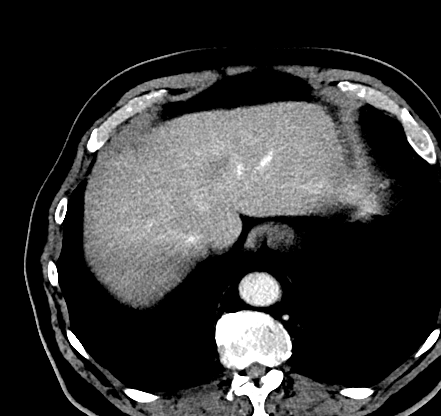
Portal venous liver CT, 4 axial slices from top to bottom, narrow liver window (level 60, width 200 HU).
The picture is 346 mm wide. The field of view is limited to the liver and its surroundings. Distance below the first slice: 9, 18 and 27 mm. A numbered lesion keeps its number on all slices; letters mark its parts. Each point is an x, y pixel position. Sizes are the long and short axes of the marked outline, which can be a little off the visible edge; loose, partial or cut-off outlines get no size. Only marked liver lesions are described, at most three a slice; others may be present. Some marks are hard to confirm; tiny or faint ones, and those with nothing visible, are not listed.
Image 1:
(1) Ovoid hypoattenuating focal lesion in the left lobe, about 2.2 x 1.5 cm. It measures about 70 HU against about 95 HU in the liver around it. It lies at (214, 170).
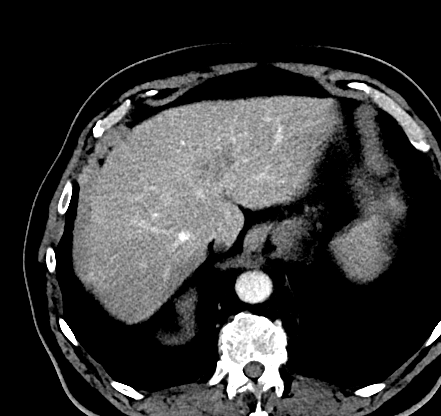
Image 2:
(1) An ovoid hypoattenuating mass is seen in the left hepatic lobe; it measures about 3.4 x 2.0 cm on this slice. It is hypoattenuating to the liver parenchyma by about 20 HU (70 versus 90 HU). Position: (213, 170).
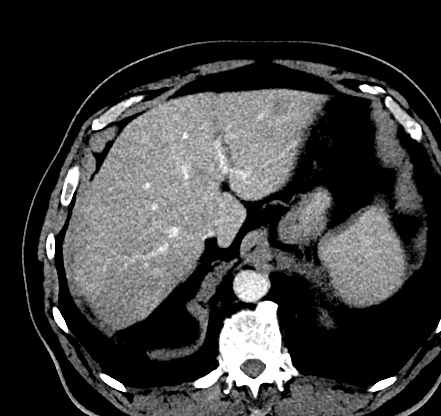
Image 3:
Two focal liver lesions are marked on this slice. (1) Faintly hypoattenuating focal lesion, mostly in the left hepatic lobe, at (201, 174). (2) 1.2 x 0.9 cm ovoid hypoattenuating lesion in the left hepatic lobe, at (278, 109). Lesion 1 is hypoattenuating to the liver parenchyma by about 15 HU (75 versus 90 HU).
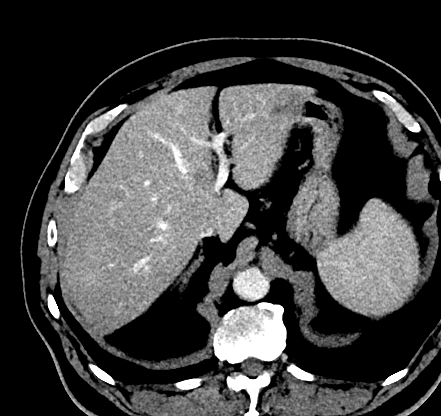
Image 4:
Two focal liver lesions are marked on this slice. (2) Hypoattenuating focal lesion in the left hepatic lobe, at (281, 111). (1) Hypoattenuating lesion, in the left lobe, at (201, 176). It is larger on the slices above. Lesion 2 is hypoattenuating to the liver parenchyma by about 25 HU (50 versus 75 HU).
Conclusion: These slices show two marked liver lesions in the left lobe.